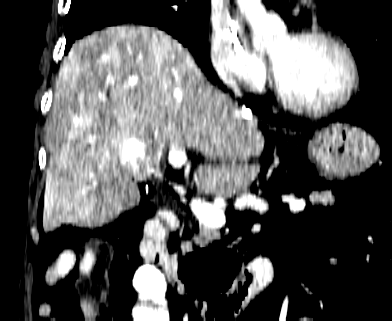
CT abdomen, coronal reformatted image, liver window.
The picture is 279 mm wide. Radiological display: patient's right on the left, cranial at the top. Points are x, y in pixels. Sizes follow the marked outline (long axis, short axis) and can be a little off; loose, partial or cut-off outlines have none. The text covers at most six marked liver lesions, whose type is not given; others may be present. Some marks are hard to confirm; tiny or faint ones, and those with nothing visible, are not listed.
{"findings": "There is a slightly hypoattenuating lesion in the right liver lobe.", "appearance": "It measures about 110 HU against about 120 HU in the liver around it.", "position": "(88, 53).", "impression": "Slightly hypoattenuating lesion in the right liver lobe."}